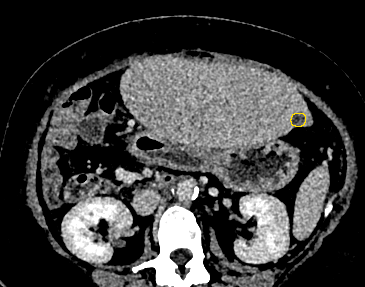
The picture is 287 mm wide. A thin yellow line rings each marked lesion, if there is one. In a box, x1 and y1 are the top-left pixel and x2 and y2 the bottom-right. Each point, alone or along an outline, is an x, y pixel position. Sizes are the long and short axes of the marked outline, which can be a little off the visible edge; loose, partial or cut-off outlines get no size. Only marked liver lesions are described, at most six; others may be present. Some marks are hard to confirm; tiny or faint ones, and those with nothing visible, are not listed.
Liver CT with intravenous contrast, portal venous phase, axial slice, narrow liver window (level 70, width 150 HU).
{"findings": "This slice shows a round hypoattenuating focal lesion in the liver, about 11 x 10 mm.", "appearance": "It is hypoattenuating to the liver parenchyma by about 45 HU (35 versus 80 HU).", "impression": "Round hypoattenuating focal lesion in the liver, 1.1 cm on this slice."}